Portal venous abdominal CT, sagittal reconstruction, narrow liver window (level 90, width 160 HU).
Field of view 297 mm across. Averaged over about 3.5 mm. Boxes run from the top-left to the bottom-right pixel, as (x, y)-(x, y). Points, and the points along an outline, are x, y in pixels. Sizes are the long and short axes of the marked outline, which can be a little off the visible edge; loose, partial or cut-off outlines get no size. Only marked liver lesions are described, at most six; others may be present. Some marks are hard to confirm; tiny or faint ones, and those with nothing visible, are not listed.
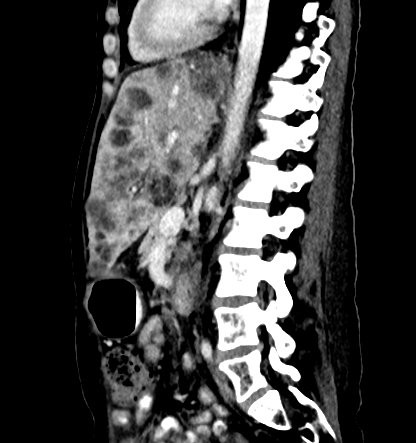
Findings: There are at least six marked areas on this plane; they are parts of at least three liver lesions. (1a) Large hypoattenuating part mainly in the left lobe, at (118, 176). (2) Ovoid hypoattenuating focal lesion, 28 by 18 mm, in the liver, within (191, 59)-(217, 97). (3) Rounded poorly enhancing, hypoattenuating lesion, 11 by 10 mm, in the left lobe, within (156, 64)-(170, 77). (1b) Hypoattenuating part, 11 by 9 mm, in the left lobe, within (91, 260)-(103, 275). (1c) 10 by 7 mm poorly enhancing, hypoattenuating part in the liver, within (194, 144)-(203, 156). (1d) Hypoattenuating part, 6 by 4 mm, in the liver, within (160, 133)-(165, 140). Part 1a is hypoattenuating to the liver parenchyma by about 30 HU (75 versus 105 HU). It shows heterogeneous contrast enhancement, from about 45 to 105 HU. Its outline is notched, as when neighboring lesions touch.
IMPRESSION: Multiple liver lesions. All are hypoattenuating to the liver.